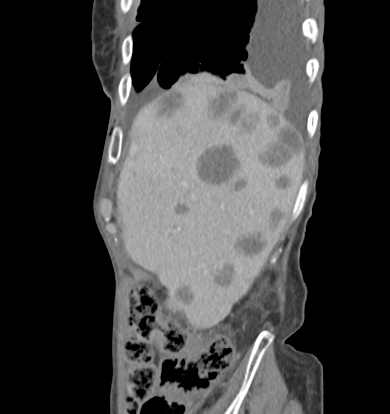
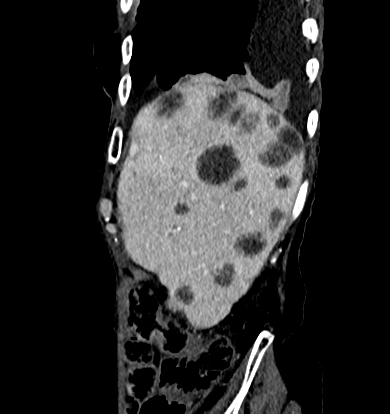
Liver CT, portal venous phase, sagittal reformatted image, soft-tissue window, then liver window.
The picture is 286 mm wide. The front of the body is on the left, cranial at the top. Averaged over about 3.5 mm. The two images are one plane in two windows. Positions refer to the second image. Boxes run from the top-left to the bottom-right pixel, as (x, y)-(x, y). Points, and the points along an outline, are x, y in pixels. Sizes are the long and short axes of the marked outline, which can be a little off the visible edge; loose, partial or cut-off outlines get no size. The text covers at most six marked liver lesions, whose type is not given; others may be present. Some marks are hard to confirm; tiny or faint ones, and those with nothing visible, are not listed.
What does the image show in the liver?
There are ten marked areas on this plane; they are parts of six liver lesions. (1a) Poorly enhancing, hypoattenuating part, 4.0 x 3.3 cm, in the right hepatic lobe, within (197, 145)-(246, 190). (1b) Lobulated hypoattenuating, poorly enhancing part, 3.9 x 3.3 cm overall, in the right liver lobe, toward the back, within (260, 115)-(304, 167). (1c) Poorly enhancing, hypoattenuating part in the right liver lobe, 3.8 x 2.4 cm overall, within (207, 90)-(256, 131). (1d) Ovoid hypoattenuating, poorly enhancing part, 2.5 x 1.9 cm, in the right hepatic lobe, within (154, 90)-(183, 119). (2a) Hypoattenuating, poorly enhancing part, 2.3 x 1.8 cm, in the right lobe, toward the back, within (234, 233)-(265, 257). (2b) Poorly enhancing, hypoattenuating part, 1.8 x 1.4 cm, in the right hepatic lobe, within (214, 264)-(233, 286).
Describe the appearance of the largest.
Part 1a is hypoattenuating to the liver parenchyma by about 65 HU (35 versus 100 HU).